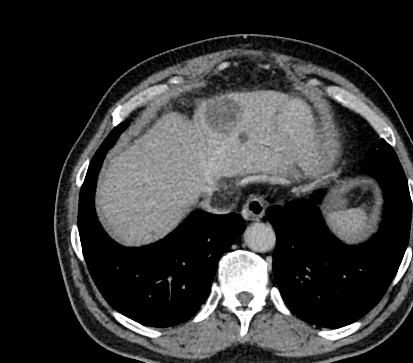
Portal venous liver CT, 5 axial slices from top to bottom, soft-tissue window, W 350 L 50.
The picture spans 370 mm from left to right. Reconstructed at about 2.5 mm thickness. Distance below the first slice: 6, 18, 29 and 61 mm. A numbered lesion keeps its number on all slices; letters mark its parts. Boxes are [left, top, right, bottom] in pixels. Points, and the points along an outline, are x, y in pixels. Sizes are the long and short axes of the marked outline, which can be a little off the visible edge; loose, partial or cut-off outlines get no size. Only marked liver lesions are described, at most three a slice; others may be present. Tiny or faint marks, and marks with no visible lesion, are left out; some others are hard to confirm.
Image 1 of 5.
This slice shows at least two marked liver lesions. (1) Round hypoattenuating, poorly enhancing lesion, 35 by 33 mm, in the liver, within [204, 97, 242, 133]. (2) Hypoattenuating lesion, 10 by 9 mm, in the liver, within [239, 132, 248, 142]. Lesion 1 measures about 35 HU against about 85 HU in the liver around it.
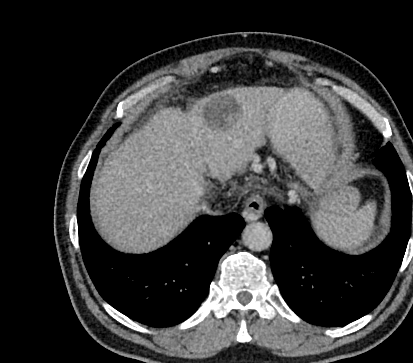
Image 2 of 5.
(1) This slice shows a hypoattenuating mass in the liver, about 36 by 34 mm. It measures about 30 HU against about 85 HU in the liver around it. Its bounding box is [202, 94, 242, 131].
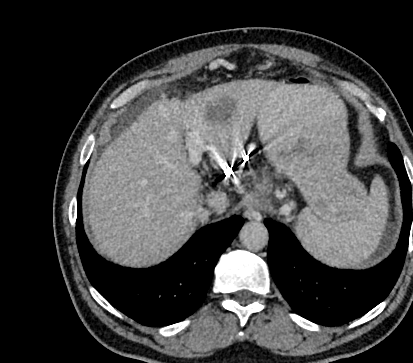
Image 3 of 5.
(1) This slice shows a poorly enhancing, hypoattenuating mass in the liver, about 31 by 25 mm. It is hypoattenuating to the liver parenchyma by about 55 HU (35 versus 90 HU). Position: [205, 95, 235, 125].
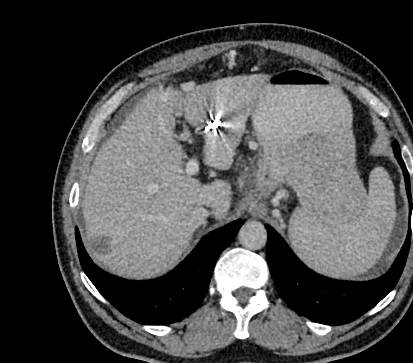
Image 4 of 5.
(3) There is a round hypoattenuating, poorly enhancing lesion in the liver, measuring about 22 by 19 mm. It measures about 35 HU against about 85 HU in the liver around it. Its bounding box is [89, 235, 110, 255].
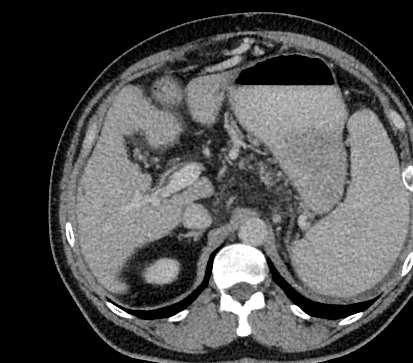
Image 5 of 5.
(4) A hypoattenuating lesion is seen in the liver; it measures about 4 mm on this slice. It is too small to characterize. Location on the image: [82, 190, 85, 194].
Conclusion: Four marked liver lesions are seen on these slices. The largest spans 37 mm transverse, 36 mm anteroposterior and 35 mm craniocaudal, volume about 24 mL.